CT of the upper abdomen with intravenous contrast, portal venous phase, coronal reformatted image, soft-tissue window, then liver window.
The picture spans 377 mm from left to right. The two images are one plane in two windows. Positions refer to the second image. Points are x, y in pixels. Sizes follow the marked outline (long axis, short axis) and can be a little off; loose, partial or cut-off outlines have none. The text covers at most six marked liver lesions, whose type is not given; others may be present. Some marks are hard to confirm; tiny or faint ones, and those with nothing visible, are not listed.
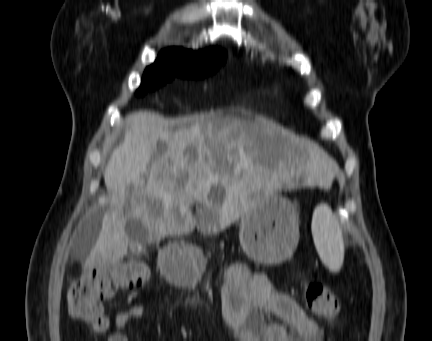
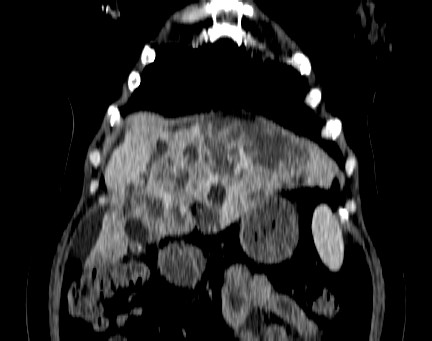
One marked liver lesion appears as two separate parts on this plane. (1a) Large hypoattenuating part, mainly in the left lobe, at (231, 147). (1b) Hypoattenuating part, in the left liver lobe, at (259, 198). Part 1a's attenuation is about 50 HU; the adjacent liver is about 80 HU. It enhances only in part, measuring from about 20 to 85 HU. It may consist of adjoining lesions.